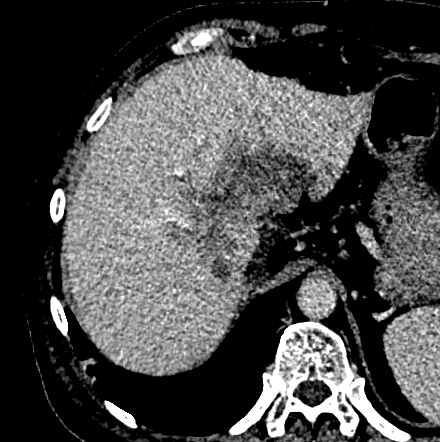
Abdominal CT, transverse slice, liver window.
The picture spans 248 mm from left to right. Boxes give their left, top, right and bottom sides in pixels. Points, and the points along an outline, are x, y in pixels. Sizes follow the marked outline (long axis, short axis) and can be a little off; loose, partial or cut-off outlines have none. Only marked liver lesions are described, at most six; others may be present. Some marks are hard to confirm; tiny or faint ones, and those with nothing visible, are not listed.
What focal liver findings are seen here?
Large lobulated hypoattenuating lesion in the liver.
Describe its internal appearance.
Its attenuation is about 65 HU; the adjacent liver is about 95 HU. Its attenuation is heterogeneous, from about 30 to 100 HU. Its outline is notched, as when neighboring lesions touch.
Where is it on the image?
Location on the image: (254, 181).